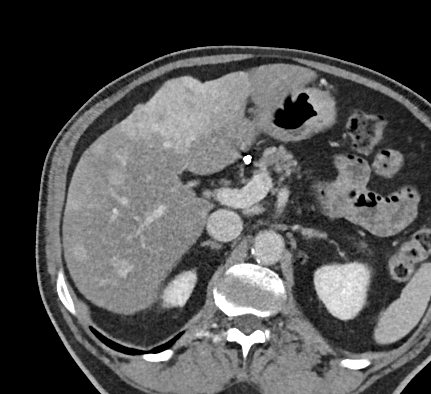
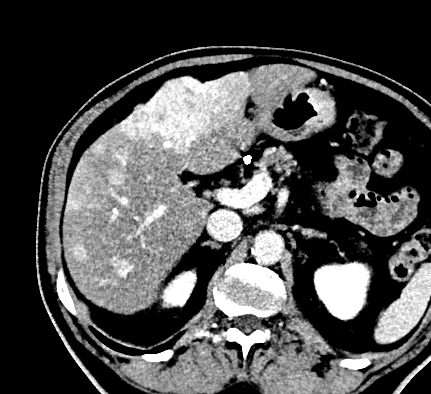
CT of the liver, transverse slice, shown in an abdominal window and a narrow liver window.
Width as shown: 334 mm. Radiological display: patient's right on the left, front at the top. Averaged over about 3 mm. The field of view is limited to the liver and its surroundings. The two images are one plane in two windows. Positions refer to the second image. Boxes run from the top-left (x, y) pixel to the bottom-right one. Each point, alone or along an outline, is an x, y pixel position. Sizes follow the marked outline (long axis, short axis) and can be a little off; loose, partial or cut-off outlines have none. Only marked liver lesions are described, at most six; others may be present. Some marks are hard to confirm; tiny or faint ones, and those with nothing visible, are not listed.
This slice shows at least three marked liver lesions. (1) Hyperattenuating lesion in the liver, abutting the liver capsule, at (183, 103). (2) Rounded hyperattenuating lesion, 1.1 x 1.0 cm, in the right liver lobe, toward the back, outline 77,246 81,246 85,250 86,255 82,259 76,257 74,254 73,251. (3) Hyperattenuating lesion, in the right liver lobe, toward the back, at (121, 269).